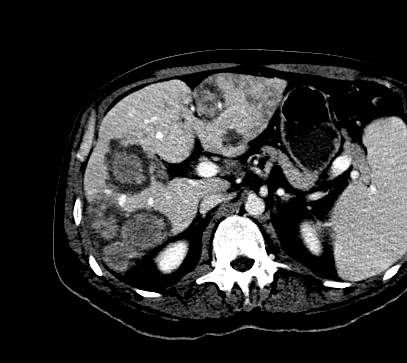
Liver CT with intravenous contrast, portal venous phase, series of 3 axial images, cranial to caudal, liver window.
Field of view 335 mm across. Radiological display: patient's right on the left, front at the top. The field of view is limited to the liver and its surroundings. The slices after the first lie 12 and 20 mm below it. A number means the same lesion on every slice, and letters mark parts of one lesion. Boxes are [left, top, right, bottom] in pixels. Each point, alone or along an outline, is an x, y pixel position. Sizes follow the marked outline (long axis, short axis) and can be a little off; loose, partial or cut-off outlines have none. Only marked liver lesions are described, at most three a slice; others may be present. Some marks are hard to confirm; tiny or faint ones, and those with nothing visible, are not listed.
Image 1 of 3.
There are six marked areas on this slice; they are parts of four liver lesions. (1a) Large hypoattenuating part in the right hepatic lobe, at (112, 234). (1b) Hypoattenuating, poorly enhancing part, 49 by 40 mm, in the right hepatic lobe, within [105, 139, 154, 193]. (2) Hypoattenuating focal lesion mostly in the left hepatic lobe, at (208, 99). Part 1a is hypoattenuating to the liver parenchyma by about 45 HU (65 versus 110 HU).
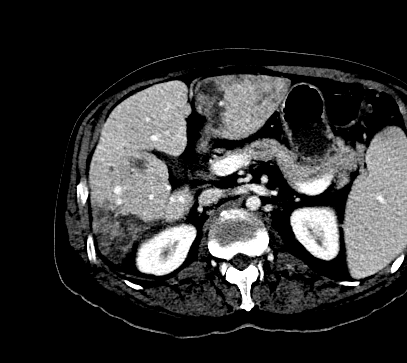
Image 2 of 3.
This slice shows three marked areas, which belong to two liver lesions. (1a) Poorly enhancing, hypoattenuating part, in the right liver lobe, subcapsular, at (115, 232). This slice passes near its lower end. (2) Poorly enhancing, hypoattenuating mass lesion, 40 by 22 mm, mainly in the left lobe, within [196, 80, 222, 127]. (1b) Hypoattenuating part, in the right hepatic lobe, at (139, 164). It is larger on the slices above. Part 1a is hypoattenuating to the liver parenchyma by about 55 HU (55 versus 110 HU).
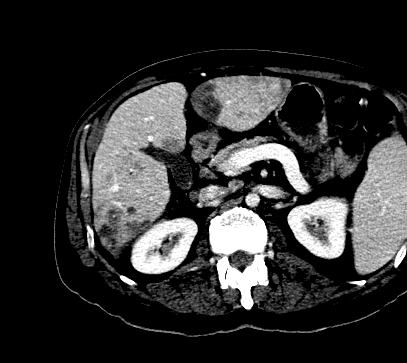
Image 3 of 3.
Four marked liver lesions are seen on this slice. (1) Hypoattenuating mass, in the right lobe, subcapsular, at (112, 234). This slice passes near its lower end. (2) 31 by 20 mm oval poorly enhancing, hypoattenuating lesion mostly in the left hepatic lobe, within [195, 83, 220, 119]. (3) 16 by 12 mm oval hypoattenuating lesion in the liver, within [163, 139, 181, 152]. Lesion 1's attenuation is about 65 HU; the adjacent liver is about 105 HU. It is partially enhancing, ranging from about 30 to 95 HU.
Summary: Six marked liver lesions are seen on these slices in both lobes.